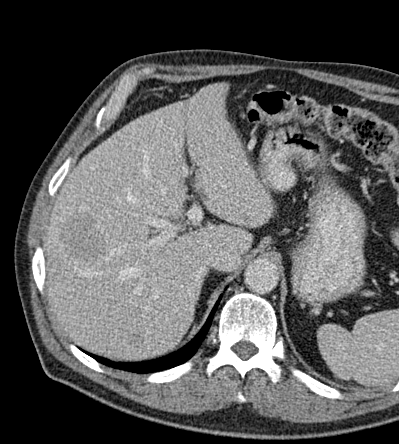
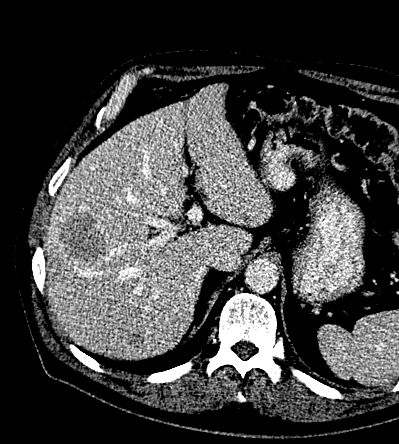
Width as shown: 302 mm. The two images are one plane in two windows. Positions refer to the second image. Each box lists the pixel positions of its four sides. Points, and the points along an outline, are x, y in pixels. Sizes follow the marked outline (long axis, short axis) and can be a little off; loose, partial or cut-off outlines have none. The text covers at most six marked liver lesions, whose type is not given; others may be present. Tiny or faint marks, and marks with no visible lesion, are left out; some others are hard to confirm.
Portal venous CT of the liver, axial image, shown in an abdominal window and a narrow liver window.
This slice shows at least two marked liver lesions. (1) Round hypoattenuating lesion, 3.9 x 3.3 cm, in the right liver lobe, outline (80, 213) (86, 213) (95, 220) (97, 227) (103, 235) (105, 241) (104, 253) (94, 260) (84, 260) (71, 255) (65, 249) (63, 243) (59, 238) (61, 225) (70, 216). (2) 1.2 x 1.1 cm round hypoattenuating focal lesion in the right lobe, outline (133, 333) (141, 333) (144, 338) (143, 342) (138, 346) (134, 346) (129, 343) (129, 336). Lesion 1's attenuation is about 75 HU; the adjacent liver is about 100 HU.